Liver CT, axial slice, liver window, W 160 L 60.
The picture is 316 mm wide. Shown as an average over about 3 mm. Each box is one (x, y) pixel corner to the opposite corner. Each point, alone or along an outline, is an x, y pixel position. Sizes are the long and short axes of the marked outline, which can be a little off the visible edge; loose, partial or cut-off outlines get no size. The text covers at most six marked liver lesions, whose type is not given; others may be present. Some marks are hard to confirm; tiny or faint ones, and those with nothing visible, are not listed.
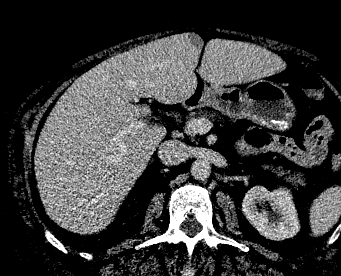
FINDINGS: Oval hypoattenuating lesion in the left liver lobe, about 12 by 9 mm. It measures about 45 HU against about 70 HU in the liver around it. Its edge follows 190,34 194,34 199,38 199,43 197,45 195,45 191,42 189,38.
Impression: Oval hypoattenuating lesion, 1.2 cm, in the left liver lobe.